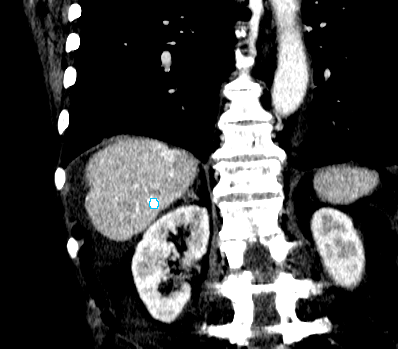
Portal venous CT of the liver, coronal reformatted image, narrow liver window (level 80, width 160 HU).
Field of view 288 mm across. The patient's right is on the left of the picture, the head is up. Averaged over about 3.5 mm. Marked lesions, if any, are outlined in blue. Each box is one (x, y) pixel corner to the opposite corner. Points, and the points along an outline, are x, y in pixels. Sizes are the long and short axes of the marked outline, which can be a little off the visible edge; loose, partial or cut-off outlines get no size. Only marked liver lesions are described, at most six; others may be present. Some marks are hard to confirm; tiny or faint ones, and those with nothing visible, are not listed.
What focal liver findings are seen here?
This plane shows a hyperattenuating lesion in the right hepatic lobe, about 7 mm. It is too small to characterize.